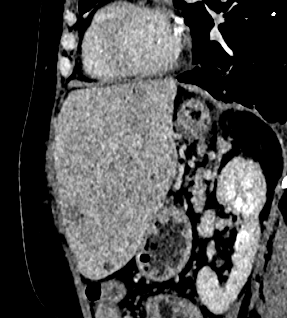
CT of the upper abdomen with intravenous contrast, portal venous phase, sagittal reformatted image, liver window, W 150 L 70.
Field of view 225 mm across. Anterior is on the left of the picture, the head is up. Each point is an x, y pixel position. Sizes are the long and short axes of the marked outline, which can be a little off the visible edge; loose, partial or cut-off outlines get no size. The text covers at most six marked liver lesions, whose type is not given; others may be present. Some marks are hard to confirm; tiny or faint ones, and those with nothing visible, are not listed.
Description: This plane shows two marked liver lesions. (1) Rounded hypoattenuating focal lesion, 14 by 12 mm, in the liver, at (73, 213). (2) 7 mm hypoattenuating lesion in the liver, at (107, 266). Lesion 1 is hypoattenuating to the liver parenchyma by about 20 HU (60 versus 80 HU).
Summary: Multiple liver lesions, up to 1.4 cm here.